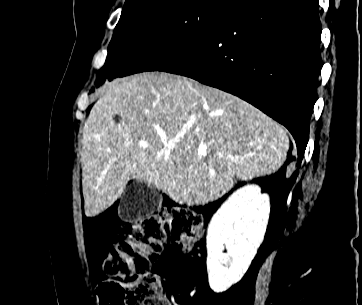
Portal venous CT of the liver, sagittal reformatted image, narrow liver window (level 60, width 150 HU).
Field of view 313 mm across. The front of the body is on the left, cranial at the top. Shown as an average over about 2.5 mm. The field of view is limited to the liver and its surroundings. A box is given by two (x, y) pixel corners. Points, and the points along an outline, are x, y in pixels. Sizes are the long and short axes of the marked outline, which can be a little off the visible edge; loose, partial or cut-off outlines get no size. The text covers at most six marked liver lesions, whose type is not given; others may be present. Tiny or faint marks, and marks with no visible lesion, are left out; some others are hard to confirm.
FINDINGS: A hypoattenuating lesion is seen in the liver; it measures about 0.9 x 0.7 cm on this plane. It lies within (113, 114)-(120, 123).
Conclusion: Hypoattenuating lesion, 9 mm, in the liver.